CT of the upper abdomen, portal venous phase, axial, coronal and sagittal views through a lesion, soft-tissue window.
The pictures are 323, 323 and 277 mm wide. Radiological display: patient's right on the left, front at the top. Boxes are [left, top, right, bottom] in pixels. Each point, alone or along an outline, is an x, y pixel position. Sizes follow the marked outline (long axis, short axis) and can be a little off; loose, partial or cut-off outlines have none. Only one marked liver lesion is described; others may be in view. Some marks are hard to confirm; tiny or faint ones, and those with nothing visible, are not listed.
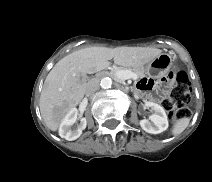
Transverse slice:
This slice shows an ovoid hypoattenuating mass in the right liver lobe, about 36 x 20 mm. It is hypoattenuating to the liver parenchyma by about 25 HU (90 versus 115 HU). Its bounding box is [53, 100, 68, 120].
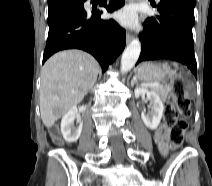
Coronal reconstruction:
It lies at (57, 111).
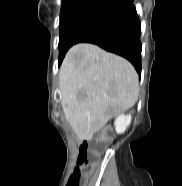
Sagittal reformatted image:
27 x 18 mm. It lies within [104, 104, 120, 116].
IMPRESSION: Ovoid hypoattenuating mass in the right liver lobe.